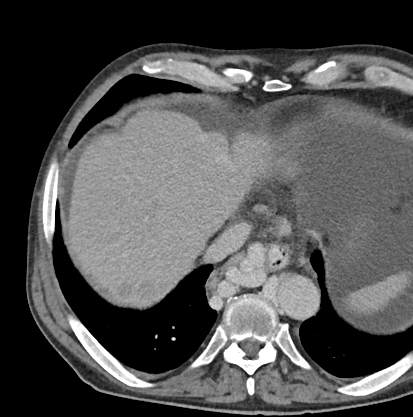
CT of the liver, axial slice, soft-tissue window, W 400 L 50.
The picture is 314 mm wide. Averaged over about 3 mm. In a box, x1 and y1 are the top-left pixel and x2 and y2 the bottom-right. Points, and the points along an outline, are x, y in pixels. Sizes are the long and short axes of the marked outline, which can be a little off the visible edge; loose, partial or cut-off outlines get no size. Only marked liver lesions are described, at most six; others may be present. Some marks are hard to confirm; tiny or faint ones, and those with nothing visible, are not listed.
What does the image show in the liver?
This slice shows a round hypoattenuating lesion in the right hepatic lobe, toward the back, about 1.1 x 1.0 cm.
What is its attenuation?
It is hypoattenuating to the liver parenchyma by about 25 HU (70 versus 95 HU).
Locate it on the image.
Its outline runs through 122,284 128,284 131,287 130,293 125,296 120,295 118,291 119,287.